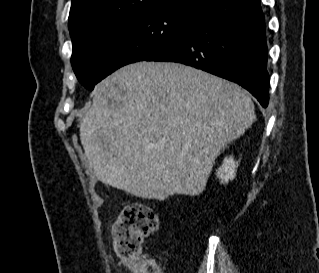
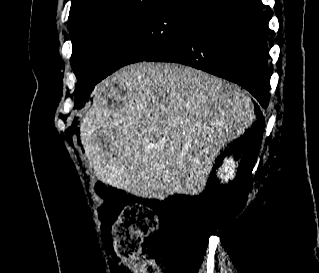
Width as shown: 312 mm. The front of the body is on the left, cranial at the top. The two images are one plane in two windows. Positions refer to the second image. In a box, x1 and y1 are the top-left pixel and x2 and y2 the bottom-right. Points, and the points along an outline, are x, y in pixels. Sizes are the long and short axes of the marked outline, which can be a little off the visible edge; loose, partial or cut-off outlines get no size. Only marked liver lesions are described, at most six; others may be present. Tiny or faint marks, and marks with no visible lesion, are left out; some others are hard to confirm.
Liver CT, portal venous phase, sagittal reconstruction, soft-tissue window, then liver window.
This plane shows three marked liver lesions. (1) Slightly hypoattenuating lesion, mostly in the right hepatic lobe, at (109, 143). (2) 30 by 25 mm hypoattenuating mass in the liver, outline 111,81 120,82 124,85 126,89 126,94 124,97 122,105 115,110 109,110 107,108 105,101 100,94 101,90. (3) Slightly hypoattenuating lesion, in the right liver lobe, at (160, 94). Lesion 1's attenuation is about 65 HU; the adjacent liver is about 80 HU.